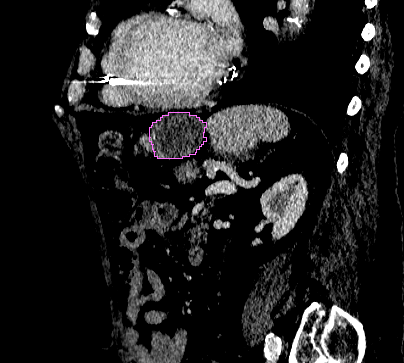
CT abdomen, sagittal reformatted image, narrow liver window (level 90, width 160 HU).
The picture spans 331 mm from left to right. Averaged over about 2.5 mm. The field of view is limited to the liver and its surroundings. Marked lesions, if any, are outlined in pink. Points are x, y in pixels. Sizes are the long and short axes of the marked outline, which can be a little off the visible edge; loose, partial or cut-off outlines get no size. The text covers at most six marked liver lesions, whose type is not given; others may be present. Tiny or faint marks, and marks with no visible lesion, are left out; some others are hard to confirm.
FINDINGS: This plane shows a lesion in the left liver lobe, about 49 by 39 mm. Its attenuation is heterogeneous, from about 25 to 70 HU.
Summary: Lesion in the left liver lobe, up to 4.9 cm here.